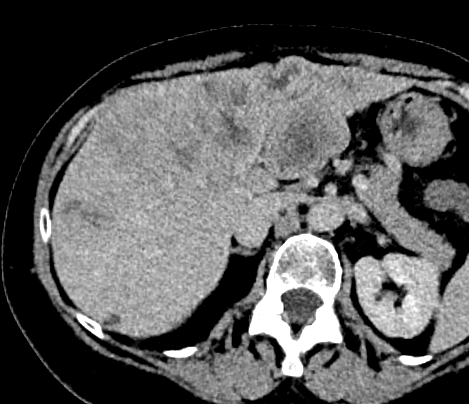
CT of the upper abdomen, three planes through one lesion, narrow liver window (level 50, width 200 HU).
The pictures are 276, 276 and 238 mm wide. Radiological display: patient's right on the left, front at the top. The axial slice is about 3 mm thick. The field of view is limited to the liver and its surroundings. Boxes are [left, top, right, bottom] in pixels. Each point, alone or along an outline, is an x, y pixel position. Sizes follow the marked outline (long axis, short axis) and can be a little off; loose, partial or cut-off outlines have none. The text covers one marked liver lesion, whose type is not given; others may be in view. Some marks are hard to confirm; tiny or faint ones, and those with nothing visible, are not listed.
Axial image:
This slice shows a hypoattenuating mass lesion mainly in the left lobe, about 49 x 38 mm. It measures about 50 HU against about 70 HU in the liver around it. Its outline runs through 312,97 320,97 329,106 337,119 342,143 323,160 306,170 293,172 282,171 269,153 270,128 275,121 283,117 300,101.
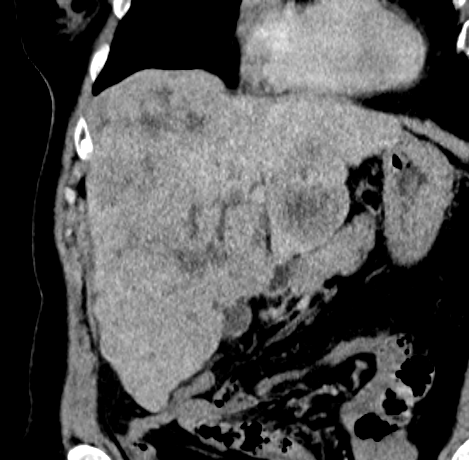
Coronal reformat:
64 x 43 mm. Outline: 310,136 320,136 333,151 335,169 329,177 332,184 341,190 343,198 337,220 329,230 312,242 300,242 288,233 283,232 274,222 271,215 270,197 275,180 283,167 288,153 295,144.
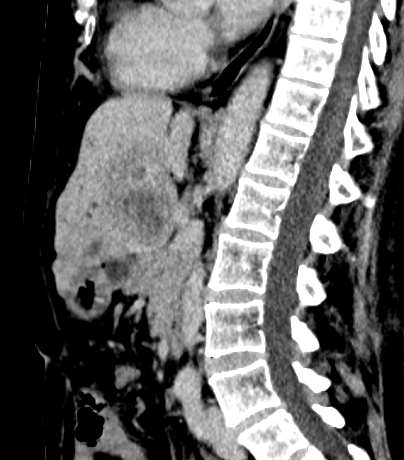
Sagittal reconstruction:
62 x 42 mm. Its outline runs through 141,139 149,141 158,151 160,163 158,169 161,172 164,188 171,200 169,220 162,235 151,244 144,244 125,237 110,222 101,206 103,175 109,161 119,149 126,148.
Impression: Hypoattenuating mass lesion mainly in the left lobe.